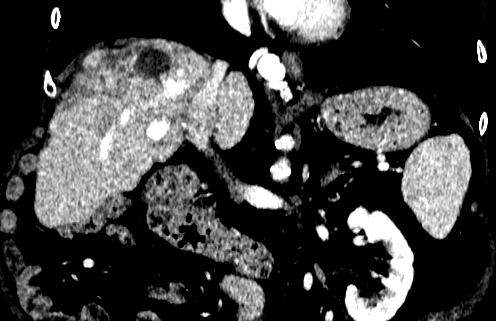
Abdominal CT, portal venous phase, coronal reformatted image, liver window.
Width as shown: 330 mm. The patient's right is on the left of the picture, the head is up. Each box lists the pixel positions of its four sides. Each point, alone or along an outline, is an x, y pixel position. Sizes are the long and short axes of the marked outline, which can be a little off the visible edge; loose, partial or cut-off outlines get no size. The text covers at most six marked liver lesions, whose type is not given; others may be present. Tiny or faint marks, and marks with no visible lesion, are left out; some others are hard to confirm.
FINDINGS: A hypoattenuating mass is seen in the right liver lobe. Its attenuation is about 70 HU; the adjacent liver is about 140 HU. It enhances unevenly, from about 40 to 120 HU. It may consist of adjoining lesions. Location on the image: (151, 62).
Impression: Hypoattenuating mass in the right liver lobe on this plane.